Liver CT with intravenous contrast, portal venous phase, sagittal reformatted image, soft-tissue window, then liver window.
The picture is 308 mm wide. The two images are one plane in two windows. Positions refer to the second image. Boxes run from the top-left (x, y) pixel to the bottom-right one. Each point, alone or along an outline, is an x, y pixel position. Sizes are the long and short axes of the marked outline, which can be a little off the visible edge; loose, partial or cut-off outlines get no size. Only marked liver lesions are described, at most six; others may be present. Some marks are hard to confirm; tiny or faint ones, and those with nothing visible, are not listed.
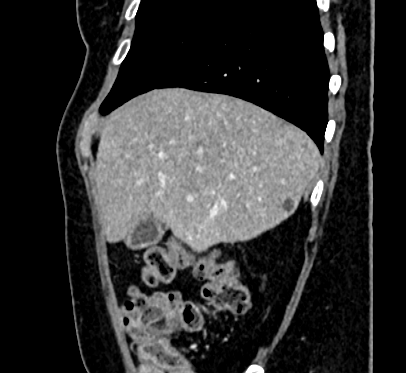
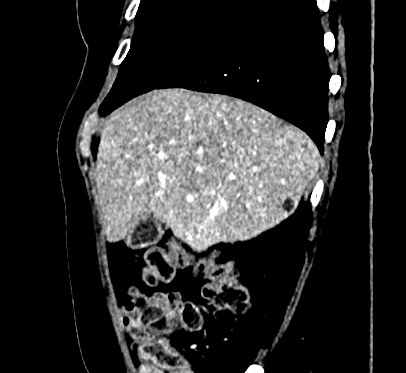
Description: Rounded hypoattenuating focal lesion in the right lobe, posteriorly, abutting the liver capsule, about 1.0 x 0.9 cm. It is hypoattenuating to the liver parenchyma by about 85 HU (10 versus 95 HU). It is well defined. Its edge follows 288,198 292,199 294,202 293,209 289,211 285,210 283,207 283,203.
IMPRESSION: Rounded hypoattenuating focal lesion, 1.0 cm, in the right lobe.